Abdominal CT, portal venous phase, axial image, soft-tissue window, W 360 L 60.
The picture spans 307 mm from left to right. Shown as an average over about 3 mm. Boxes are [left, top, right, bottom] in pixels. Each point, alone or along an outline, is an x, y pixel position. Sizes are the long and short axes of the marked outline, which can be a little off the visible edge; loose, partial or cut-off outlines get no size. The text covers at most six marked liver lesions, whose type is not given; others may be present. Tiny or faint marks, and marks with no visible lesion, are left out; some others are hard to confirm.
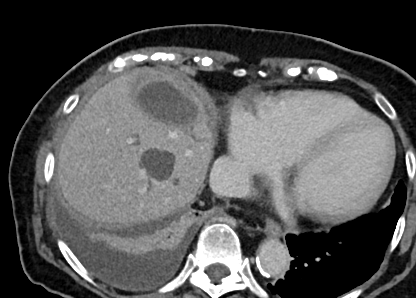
On this image: At least two marked liver lesions are seen on this slice. (1) Hypoattenuating lesion, in the liver, at (164, 100). This slice passes near its upper end. (2) Round hypoattenuating lesion, 26 x 23 mm, in the liver, within [141, 149, 173, 179]. Lesion 1 measures about 20 HU against about 75 HU in the liver around it.
Impression: Multiple liver lesions.